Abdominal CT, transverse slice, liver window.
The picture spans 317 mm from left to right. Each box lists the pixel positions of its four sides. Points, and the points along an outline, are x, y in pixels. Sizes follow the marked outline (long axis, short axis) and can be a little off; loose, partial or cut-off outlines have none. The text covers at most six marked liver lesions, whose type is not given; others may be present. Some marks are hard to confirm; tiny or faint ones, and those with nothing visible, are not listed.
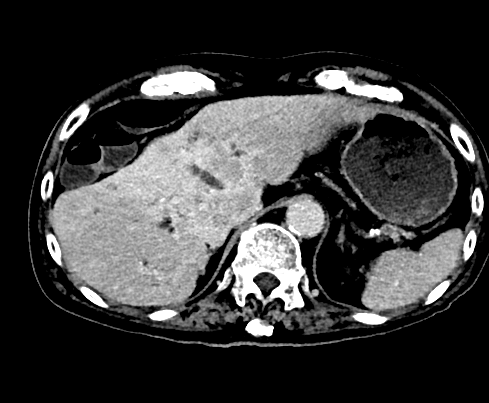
- Findings: A lesion is seen in the liver. It is larger on the slices above.
- Position: (225, 167).
- Impression: Lesion in the liver on this slice.